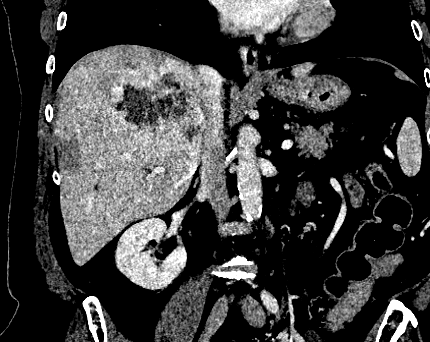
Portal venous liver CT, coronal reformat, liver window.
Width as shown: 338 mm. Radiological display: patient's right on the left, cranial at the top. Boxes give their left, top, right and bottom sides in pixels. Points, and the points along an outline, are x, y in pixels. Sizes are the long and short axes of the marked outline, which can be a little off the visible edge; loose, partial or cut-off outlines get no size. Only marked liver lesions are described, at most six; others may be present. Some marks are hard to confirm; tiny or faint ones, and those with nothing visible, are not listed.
On this image: Two marked liver lesions are seen on this plane. (1) Large lobulated hypoattenuating mass lesion mostly in the right hepatic lobe, at (160, 103). (2) 2.6 x 1.9 cm hypoattenuating lesion in the right liver lobe, outline (64, 139) (75, 140) (79, 145) (81, 153) (78, 165) (74, 169) (64, 169) (59, 162) (58, 143) (59, 140). Lesion 1 measures about 75 HU against about 110 HU in the liver around it. It is partially enhancing, ranging from about 20 to 135 HU. It could be a cluster of lesions or two adjacent lesions that have merged.
IMPRESSION: Multiple liver lesions in the right lobe.